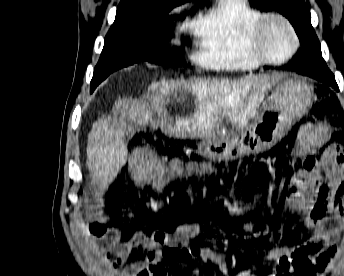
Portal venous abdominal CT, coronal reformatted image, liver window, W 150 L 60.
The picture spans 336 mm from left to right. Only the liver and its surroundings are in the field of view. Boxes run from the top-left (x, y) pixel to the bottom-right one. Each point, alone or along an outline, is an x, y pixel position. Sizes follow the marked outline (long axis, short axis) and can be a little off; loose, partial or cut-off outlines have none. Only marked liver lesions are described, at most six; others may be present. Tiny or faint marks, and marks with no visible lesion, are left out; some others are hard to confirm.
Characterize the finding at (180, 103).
Hypoattenuating mass in the left lobe, about 41 x 34 mm. It measures about 30 HU against about 75 HU in the liver around it.
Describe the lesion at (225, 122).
Round hypoattenuating focal lesion in the left liver lobe. This plane passes near its edge. It is hypoattenuating to the liver parenchyma by about 40 HU (35 versus 75 HU).